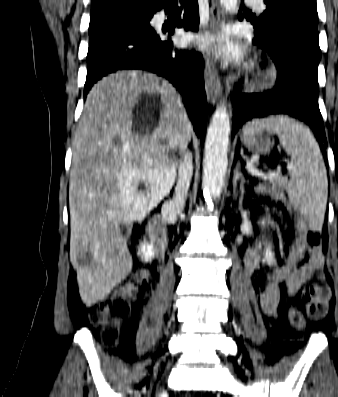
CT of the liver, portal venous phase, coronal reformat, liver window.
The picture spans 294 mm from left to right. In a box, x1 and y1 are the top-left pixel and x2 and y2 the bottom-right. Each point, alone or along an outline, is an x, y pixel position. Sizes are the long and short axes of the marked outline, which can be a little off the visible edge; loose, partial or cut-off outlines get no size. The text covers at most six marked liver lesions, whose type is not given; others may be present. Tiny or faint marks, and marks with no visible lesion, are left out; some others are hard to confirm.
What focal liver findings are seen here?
This plane shows six marked areas, which belong to four liver lesions. (1a) Lobulated part with heterogeneous enhancement mainly in the right lobe, at (143, 184). (1b) Ovoid hypoattenuating part, 42 x 27 mm, mainly in the right lobe, outline 140,93 160,93 163,106 159,117 158,127 156,128 156,130 153,131 153,134 134,134 134,131 131,130 132,110 134,104 136,103 136,100 140,96. (1c) Hypoattenuating, poorly enhancing part, in the liver, at (173, 153). (2) Round poorly enhancing, hypoattenuating lesion, in the right liver lobe, at (84, 260). Only its margin lies in this plane. (3) 13 x 8 mm ovoid hypoattenuating focal lesion in the right lobe, outline 119,224 127,224 128,234 126,235 126,237 122,237 122,235 120,234. (4) Round hypoattenuating, poorly enhancing lesion, 10 x 9 mm, in the right lobe, outline 114,135 119,135 119,137 121,138 121,144 113,144 112,138 114,137.
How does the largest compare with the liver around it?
Part 1a ranges from about 75 to 145 HU. It could be a cluster of lesions or two adjacent lesions that have merged.